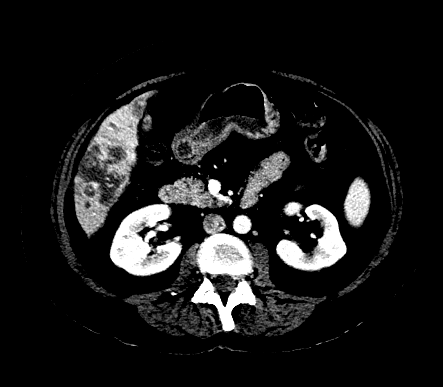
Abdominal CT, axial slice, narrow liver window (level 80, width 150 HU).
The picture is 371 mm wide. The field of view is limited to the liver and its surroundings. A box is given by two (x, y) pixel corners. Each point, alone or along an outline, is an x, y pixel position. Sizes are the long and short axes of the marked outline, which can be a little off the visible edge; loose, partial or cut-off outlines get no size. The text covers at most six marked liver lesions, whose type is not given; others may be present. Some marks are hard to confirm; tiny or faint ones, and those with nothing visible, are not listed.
- Findings: This slice shows two marked liver lesions. (1) Hypoattenuating lesion in the right lobe, subcapsular, at (100, 170). It is larger on the slices above. (2) 5 mm hypoattenuating lesion in the right hepatic lobe, within (85, 202)-(90, 207). Lesion 2 is too small to characterize.
- Appearance: Lesion 1's attenuation is about 50 HU; the adjacent liver is about 100 HU. Its attenuation is heterogeneous, from about 20 to 110 HU.
- Impression: Two liver lesions in the right lobe on this slice.